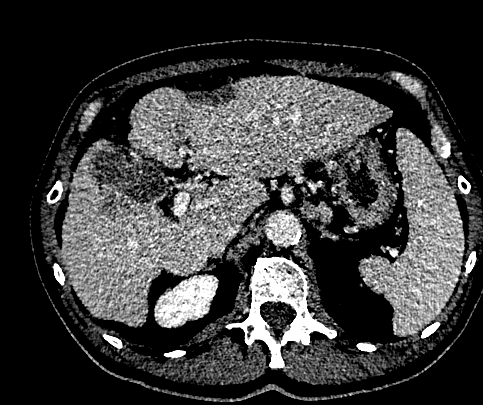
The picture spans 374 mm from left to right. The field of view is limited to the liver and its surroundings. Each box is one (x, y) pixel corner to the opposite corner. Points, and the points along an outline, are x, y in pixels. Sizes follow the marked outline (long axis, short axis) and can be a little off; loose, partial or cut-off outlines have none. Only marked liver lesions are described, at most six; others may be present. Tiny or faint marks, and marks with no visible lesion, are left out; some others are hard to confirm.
Portal venous abdominal CT, transverse slice, liver window.
FINDINGS: This slice shows three marked areas that join into one lesion outside it. (1a) 6.6 x 3.3 cm hypoattenuating, poorly enhancing part in the right lobe, outline 98,141 104,141 115,146 120,150 126,159 133,163 143,163 157,170 164,182 164,189 162,193 155,196 149,201 132,201 122,198 105,186 99,185 93,178 89,166 85,161 89,150. (1b) Hypoattenuating, poorly enhancing part, mainly in the left lobe, subcapsular, at (223, 95). (1c) Hypoattenuating part, 1.1 x 0.8 cm, in the right hepatic lobe, outline 110,201 112,201 115,206 111,214 108,213 105,209 106,203. Part 1a is hypoattenuating to the liver parenchyma by about 35 HU (55 versus 90 HU).